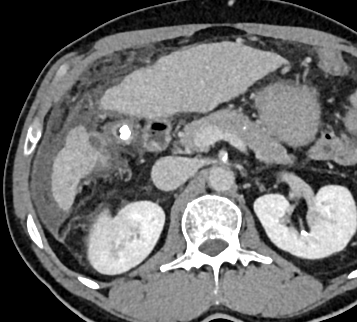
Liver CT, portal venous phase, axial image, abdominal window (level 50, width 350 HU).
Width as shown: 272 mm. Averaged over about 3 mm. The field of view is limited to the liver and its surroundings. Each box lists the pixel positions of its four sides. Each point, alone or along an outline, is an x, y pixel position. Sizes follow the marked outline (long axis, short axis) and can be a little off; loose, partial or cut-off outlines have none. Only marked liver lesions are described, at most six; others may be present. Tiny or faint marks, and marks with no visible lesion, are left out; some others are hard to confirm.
Ovoid hypoattenuating lesion in the right liver lobe, about 12 x 9 mm. It measures about 30 HU against about 100 HU in the liver around it. Its outline runs through (91, 136) (97, 136) (100, 138) (101, 146) (99, 149) (94, 148) (90, 144) (89, 138).